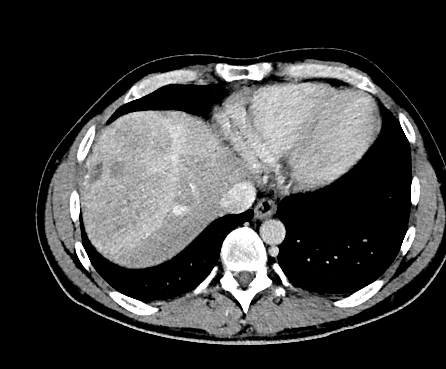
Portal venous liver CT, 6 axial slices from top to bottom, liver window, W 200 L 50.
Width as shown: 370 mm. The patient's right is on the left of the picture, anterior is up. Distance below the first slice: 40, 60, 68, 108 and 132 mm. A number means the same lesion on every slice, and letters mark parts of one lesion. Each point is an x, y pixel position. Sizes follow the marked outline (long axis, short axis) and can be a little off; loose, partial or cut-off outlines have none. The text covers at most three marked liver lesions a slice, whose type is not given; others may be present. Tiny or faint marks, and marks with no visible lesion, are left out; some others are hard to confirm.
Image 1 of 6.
(1) An oval nearly isoattenuating lesion is seen mostly in the right hepatic lobe; it measures about 112 x 74 mm on this slice.
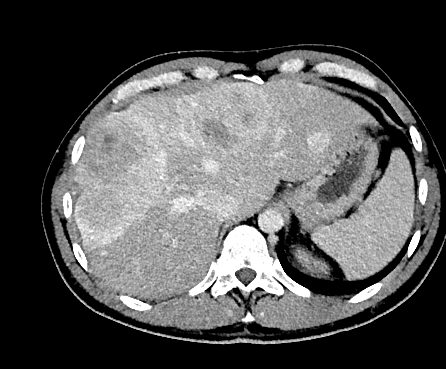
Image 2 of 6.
Three focal liver lesions are marked on this slice. (1) 110 x 69 mm ovoid faintly hyperattenuating lesion in the right hepatic lobe, at (119, 182). (2) Lesion with heterogeneous enhancement mostly in the left hepatic lobe, at (225, 118). (3) 16 x 13 mm hyperattenuating lesion in the left hepatic lobe, at (318, 141). Lesion 1 measures about 90 HU against about 80 HU in the liver around it.
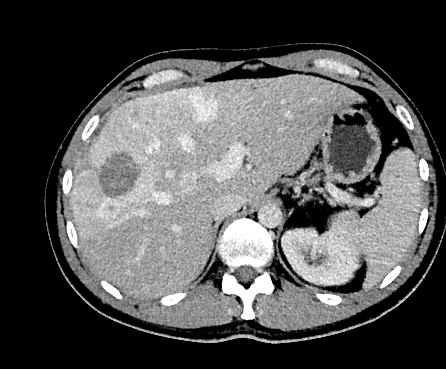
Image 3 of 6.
(1) There is a round hypoattenuating, poorly enhancing lesion in the right hepatic lobe. This slice passes near its lower end. It is hypoattenuating to the liver parenchyma by about 50 HU (50 versus 100 HU). Position: (117, 176).
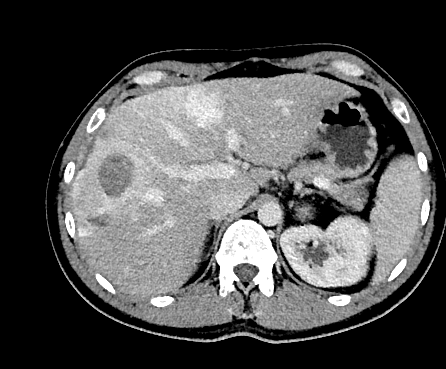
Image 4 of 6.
This slice shows two marked liver lesions. (1) Large heterogeneously enhancing lesion in the right liver lobe, at (111, 176). It is larger on the slices above. (2) Lesion in the liver, at (212, 143). Lesion 1 ranges from about 45 to 105 HU.
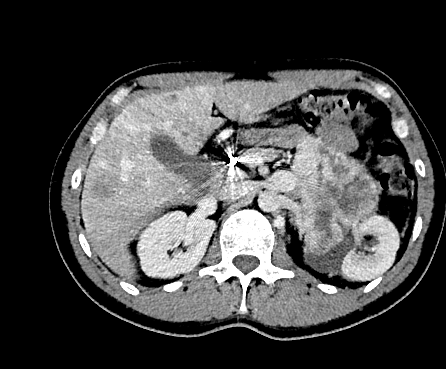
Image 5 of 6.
(4) This slice shows a rounded hypoattenuating focal lesion in the right liver lobe, about 25 x 23 mm. It measures about 70 HU against about 90 HU in the liver around it.
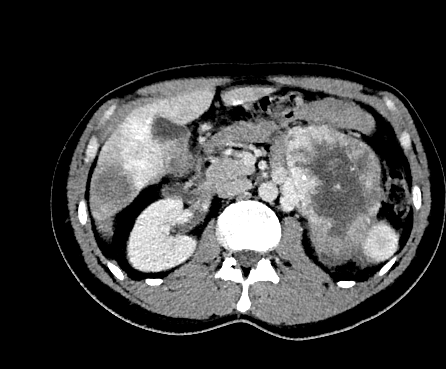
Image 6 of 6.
(4) Rounded poorly enhancing, hypoattenuating lesion in the right lobe, subcapsular, about 39 x 36 mm. It is hypoattenuating to the liver parenchyma by about 30 HU (50 versus 80 HU).
IMPRESSION: These slices show four marked liver lesions in both lobes.